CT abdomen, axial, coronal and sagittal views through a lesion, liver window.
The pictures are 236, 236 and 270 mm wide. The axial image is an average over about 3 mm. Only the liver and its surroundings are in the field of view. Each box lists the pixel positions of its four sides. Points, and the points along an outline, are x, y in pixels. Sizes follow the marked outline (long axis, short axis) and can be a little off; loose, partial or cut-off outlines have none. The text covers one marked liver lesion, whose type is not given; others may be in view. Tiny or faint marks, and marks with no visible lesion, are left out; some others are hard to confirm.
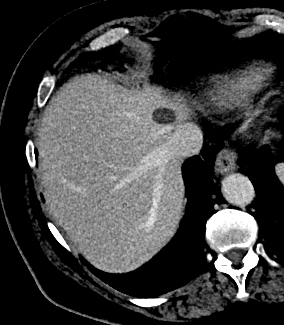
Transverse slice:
Hypoattenuating focal lesion in the liver, about 20 x 13 mm. It is hypoattenuating to the liver parenchyma by about 65 HU (20 versus 85 HU). Its margin is well defined. Position: left=152, top=108, right=175, bottom=123.
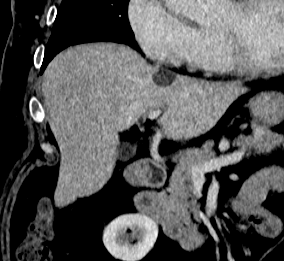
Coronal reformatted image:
20 x 15 mm. It lies within left=152, top=69, right=175, bottom=86.
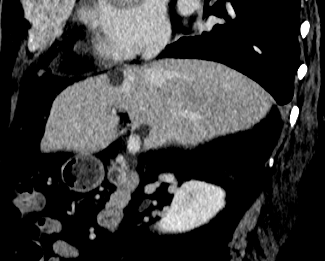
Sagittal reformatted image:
16 x 14 mm. Position: left=108, top=69, right=123, bottom=86.
IMPRESSION: The lesion spans 20 mm transverse, 13 mm anteroposterior and 15 mm craniocaudal, volume about 2.2 mL.